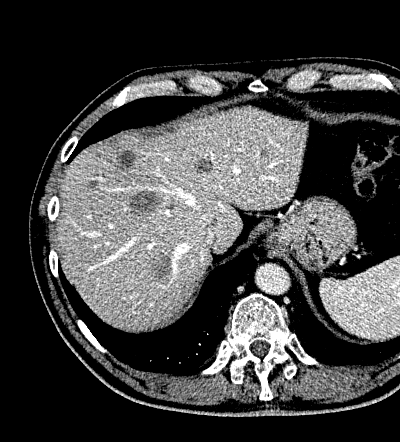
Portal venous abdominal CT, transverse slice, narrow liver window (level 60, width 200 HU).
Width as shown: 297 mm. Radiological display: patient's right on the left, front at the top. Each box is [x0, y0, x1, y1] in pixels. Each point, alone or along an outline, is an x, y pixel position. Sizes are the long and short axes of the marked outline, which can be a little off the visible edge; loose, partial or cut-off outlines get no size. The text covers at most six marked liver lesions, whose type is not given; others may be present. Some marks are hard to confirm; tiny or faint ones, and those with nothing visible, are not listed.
Six focal liver lesions are marked on this slice. (1) Ovoid poorly enhancing, hypoattenuating focal lesion in the right lobe, at (142, 202). This slice passes near its upper end. (2) Round poorly enhancing, hypoattenuating lesion in the right lobe, anteriorly, at (124, 160). This slice passes near its upper end. (3) Poorly enhancing, hypoattenuating focal lesion in the right hepatic lobe, at (162, 269). It is larger on the slices below. (4) 1.2 x 1.0 cm hypoattenuating, poorly enhancing lesion in the liver, within [196, 159, 211, 171]. (5) Hypoattenuating lesion, 0.5 cm, in the right liver lobe, within [90, 181, 95, 186]. (6) Hypoattenuating lesion, in the left liver lobe, at (263, 152). Lesion 5 is too small to characterize. Lesion 1 is hypoattenuating to the liver parenchyma by about 40 HU (50 versus 90 HU).